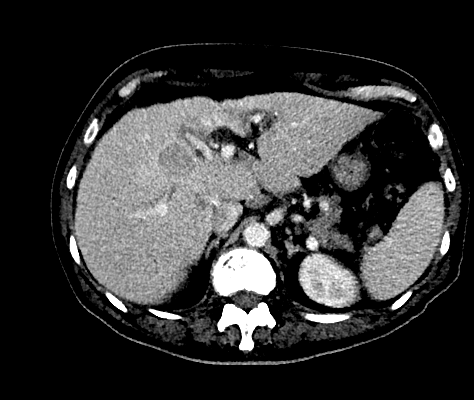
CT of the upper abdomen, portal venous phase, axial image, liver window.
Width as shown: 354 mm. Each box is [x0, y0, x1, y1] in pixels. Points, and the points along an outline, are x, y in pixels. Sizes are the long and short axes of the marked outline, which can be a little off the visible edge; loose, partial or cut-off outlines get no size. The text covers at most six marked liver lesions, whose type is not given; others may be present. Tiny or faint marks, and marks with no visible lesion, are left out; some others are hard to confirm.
Findings: Two marked liver lesions are seen on this slice. (1) Faintly hypoattenuating focal lesion, 28 by 22 mm, in the liver, within [159, 145, 194, 174]. (2) Hypoattenuating lesion in the liver, at (202, 203). Lesion 1 measures about 90 HU against about 105 HU in the liver around it.
Conclusion: Multiple liver lesions, up to 2.8 cm here.